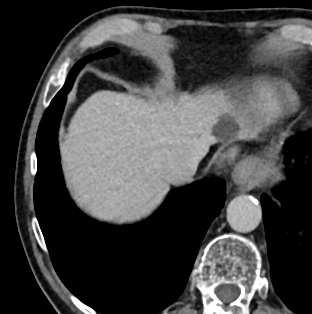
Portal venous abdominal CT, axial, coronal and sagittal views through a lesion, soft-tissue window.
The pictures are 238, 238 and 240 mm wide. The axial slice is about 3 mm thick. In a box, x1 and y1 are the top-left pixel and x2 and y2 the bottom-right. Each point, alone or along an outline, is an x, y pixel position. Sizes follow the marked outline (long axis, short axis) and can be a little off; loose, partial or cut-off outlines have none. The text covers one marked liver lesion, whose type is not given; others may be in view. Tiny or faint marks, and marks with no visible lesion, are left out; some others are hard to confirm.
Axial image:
This slice shows a hypoattenuating focal lesion in the left hepatic lobe, about 2.2 x 2.2 cm. Its attenuation is about 10 HU; the adjacent liver is about 105 HU. Location on the image: x1=211 y1=114 x2=239 y2=142.
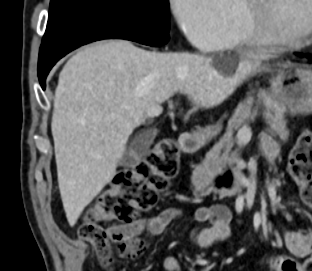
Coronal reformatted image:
Position: (226, 65).
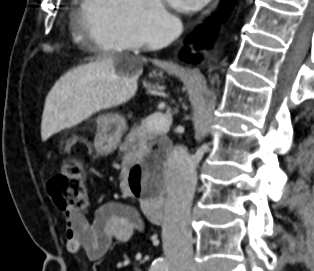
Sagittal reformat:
2.2 x 1.8 cm. Position: x1=114 y1=54 x2=142 y2=76.
Impression: Hypoattenuating focal lesion in the left hepatic lobe.